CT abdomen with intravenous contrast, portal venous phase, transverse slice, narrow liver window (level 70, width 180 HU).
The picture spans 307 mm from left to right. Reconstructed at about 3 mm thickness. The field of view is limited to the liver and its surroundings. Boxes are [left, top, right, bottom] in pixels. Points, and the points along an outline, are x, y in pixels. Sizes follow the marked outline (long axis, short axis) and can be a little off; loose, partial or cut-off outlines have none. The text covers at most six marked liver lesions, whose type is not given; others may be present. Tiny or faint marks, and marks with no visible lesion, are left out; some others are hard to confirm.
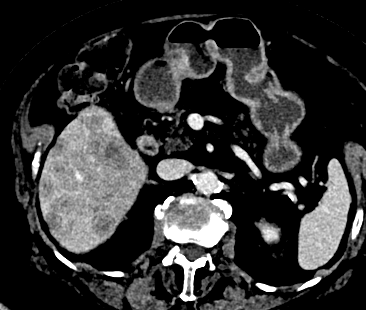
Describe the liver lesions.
This slice shows at least five marked liver lesions. (1) Lobulated hypoattenuating mass mostly in the right hepatic lobe, at (108, 150). (2) 19 x 19 mm round hypoattenuating lesion in the right hepatic lobe, posteriorly, within [93, 214, 114, 235]. (3) 15 x 12 mm hypoattenuating lesion in the right hepatic lobe, posteriorly, subcapsular, within [46, 212, 60, 229]. (4) Hypoattenuating lesion in the right liver lobe, at (47, 187). It is larger on the slices below. (5) Oval poorly enhancing, hypoattenuating focal lesion, 10 x 6 mm, in the right liver lobe, subcapsular, within [55, 140, 63, 150].
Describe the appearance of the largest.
Lesion 1 measures about 70 HU against about 90 HU in the liver around it. Its outline is notched, as when neighboring lesions touch.